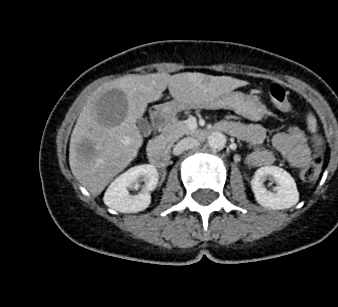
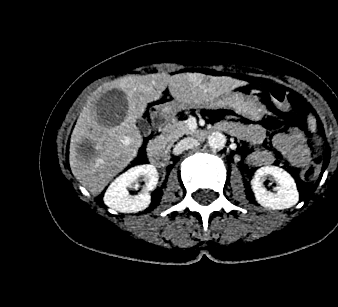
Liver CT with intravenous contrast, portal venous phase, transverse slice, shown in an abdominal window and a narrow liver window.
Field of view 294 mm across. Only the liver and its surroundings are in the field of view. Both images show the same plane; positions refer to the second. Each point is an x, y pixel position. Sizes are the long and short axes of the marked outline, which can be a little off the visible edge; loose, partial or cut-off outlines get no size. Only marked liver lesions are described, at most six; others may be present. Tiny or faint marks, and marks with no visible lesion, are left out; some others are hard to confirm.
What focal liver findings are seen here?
Two marked liver lesions are seen on this slice. (1) 35 x 32 mm rounded poorly enhancing, hypoattenuating mass lesion in the right hepatic lobe, toward the front, at (110, 108). (2) 21 x 18 mm rounded hypoattenuating, poorly enhancing lesion in the right hepatic lobe, at (86, 150).
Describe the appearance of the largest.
Lesion 1 measures about 50 HU against about 95 HU in the liver around it.